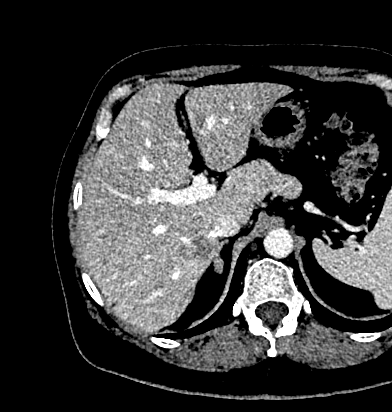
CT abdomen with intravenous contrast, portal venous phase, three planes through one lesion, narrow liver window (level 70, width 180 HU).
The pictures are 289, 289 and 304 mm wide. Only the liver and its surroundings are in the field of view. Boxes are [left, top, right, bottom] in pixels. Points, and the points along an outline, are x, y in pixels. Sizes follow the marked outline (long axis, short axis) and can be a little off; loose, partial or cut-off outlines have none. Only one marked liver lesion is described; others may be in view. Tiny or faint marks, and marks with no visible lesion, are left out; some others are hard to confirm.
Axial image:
Rounded hypoattenuating focal lesion in the right hepatic lobe, about 1.7 x 1.4 cm. Its attenuation is about 65 HU; the adjacent liver is about 90 HU. Location on the image: [193, 238, 211, 259].
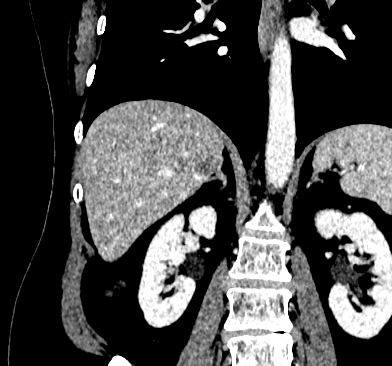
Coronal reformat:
1.5 x 1.3 cm. Position: [193, 157, 211, 174].
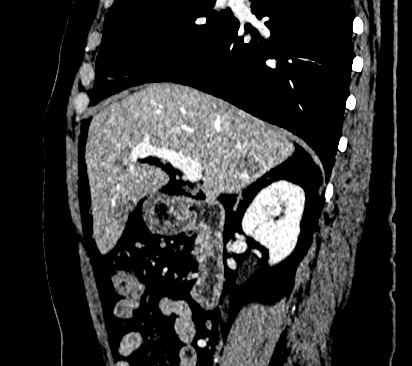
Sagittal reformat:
1.7 x 1.2 cm. Position: [238, 156, 259, 175].
Summary: The lesion spans 14 mm transverse, 16 mm anteroposterior and 15 mm craniocaudal, volume about 1.6 mL.